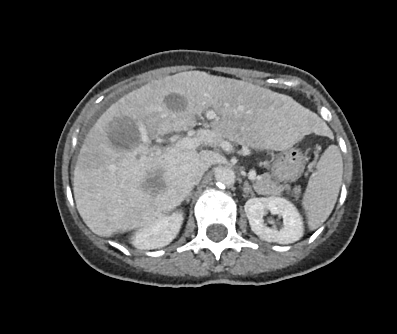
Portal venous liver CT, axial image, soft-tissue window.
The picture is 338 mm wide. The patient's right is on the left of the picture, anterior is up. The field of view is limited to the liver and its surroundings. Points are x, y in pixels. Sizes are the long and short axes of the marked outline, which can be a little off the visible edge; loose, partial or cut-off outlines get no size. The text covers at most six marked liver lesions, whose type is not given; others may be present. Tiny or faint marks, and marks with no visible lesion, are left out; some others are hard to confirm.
Findings: At least three marked liver lesions are seen on this slice. (1) 32 x 30 mm hypoattenuating, poorly enhancing lesion in the right lobe, at (123, 134). (2) 26 x 22 mm round hypoattenuating lesion in the right liver lobe, at (154, 183). (3) Oval hypoattenuating lesion, 21 x 15 mm, in the liver, at (174, 102). Lesion 1 measures about 45 HU against about 100 HU in the liver around it. Its margin is well defined.
IMPRESSION: Multiple liver lesions, up to 3.2 cm here. All are hypoattenuating to the liver.